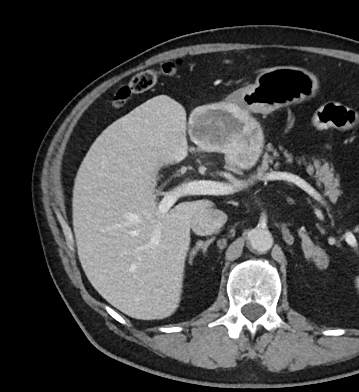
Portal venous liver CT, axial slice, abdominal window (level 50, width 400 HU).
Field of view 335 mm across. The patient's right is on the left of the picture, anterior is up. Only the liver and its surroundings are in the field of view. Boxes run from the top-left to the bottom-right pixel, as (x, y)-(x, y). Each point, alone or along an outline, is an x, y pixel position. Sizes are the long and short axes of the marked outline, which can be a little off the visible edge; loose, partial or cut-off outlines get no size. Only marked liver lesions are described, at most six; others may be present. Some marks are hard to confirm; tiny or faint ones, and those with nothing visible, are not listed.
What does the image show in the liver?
Large hypoattenuating mass lesion mostly in the left hepatic lobe.
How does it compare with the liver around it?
It measures about 65 HU against about 120 HU in the liver around it. It enhances unevenly, from about 40 to 115 HU. Its outline is notched, as when neighboring lesions touch.
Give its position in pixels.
Position: (216, 127).